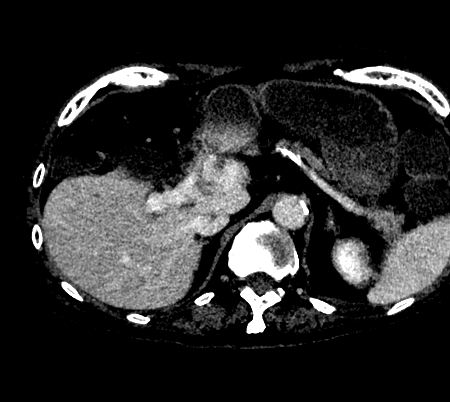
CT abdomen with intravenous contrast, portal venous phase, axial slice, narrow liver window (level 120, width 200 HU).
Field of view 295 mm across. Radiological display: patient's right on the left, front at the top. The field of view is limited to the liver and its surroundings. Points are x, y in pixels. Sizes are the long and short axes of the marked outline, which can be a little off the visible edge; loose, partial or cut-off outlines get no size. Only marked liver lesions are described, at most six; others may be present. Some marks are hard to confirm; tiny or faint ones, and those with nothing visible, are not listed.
Description: This slice shows a hyperattenuating lesion in the liver. This slice passes near its lower end. It measures about 155 HU against about 130 HU in the liver around it. It shows heterogeneous contrast enhancement, from about 105 to 185 HU. It lies at (221, 183).
Conclusion: Hyperattenuating lesion in the liver.